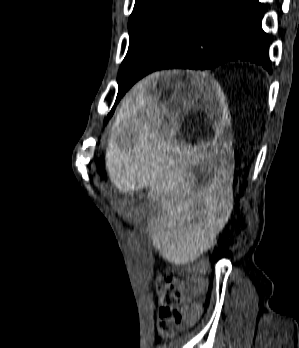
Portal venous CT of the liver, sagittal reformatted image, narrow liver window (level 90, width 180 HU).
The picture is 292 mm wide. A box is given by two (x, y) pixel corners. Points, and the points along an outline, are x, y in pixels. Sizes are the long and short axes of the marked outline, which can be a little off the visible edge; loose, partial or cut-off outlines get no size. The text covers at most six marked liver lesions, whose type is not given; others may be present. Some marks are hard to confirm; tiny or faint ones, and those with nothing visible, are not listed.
On this image: There are at least three marked areas on this plane; they are parts of at least two liver lesions. (1a) Large hypoattenuating part in the right lobe, subcapsular, at (187, 110). (2) Hypoattenuating lesion, in the right hepatic lobe, at (199, 176). (1b) 29 x 18 mm ovoid hypoattenuating part in the right liver lobe, outline (130, 123) (135, 123) (137, 127) (137, 134) (135, 142) (132, 149) (120, 149) (120, 147) (117, 144) (117, 137). Part 1a's attenuation is about 55 HU; the adjacent liver is about 90 HU. It enhances only in part, measuring from about 20 to 85 HU.
Impression: Multiple liver lesions in the right lobe. All are hypoattenuating to the liver.